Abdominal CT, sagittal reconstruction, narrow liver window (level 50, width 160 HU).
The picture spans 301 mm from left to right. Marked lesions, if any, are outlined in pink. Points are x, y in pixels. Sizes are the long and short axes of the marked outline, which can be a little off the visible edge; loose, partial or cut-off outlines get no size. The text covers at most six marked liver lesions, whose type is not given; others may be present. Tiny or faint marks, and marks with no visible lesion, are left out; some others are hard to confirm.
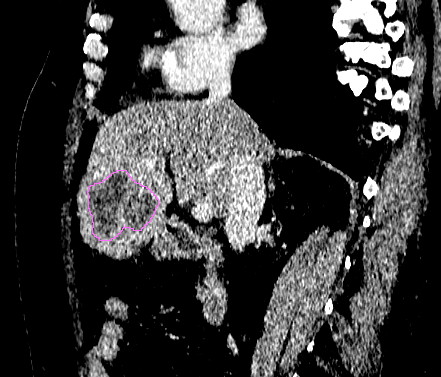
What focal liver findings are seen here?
There is a hypoattenuating lesion in the left hepatic lobe, measuring about 5.0 x 4.7 cm.
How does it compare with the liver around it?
Its attenuation is about 35 HU; the adjacent liver is about 70 HU. It is heterogeneous, ranging from about 0 to 70 HU.